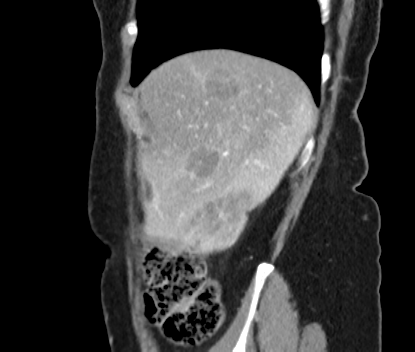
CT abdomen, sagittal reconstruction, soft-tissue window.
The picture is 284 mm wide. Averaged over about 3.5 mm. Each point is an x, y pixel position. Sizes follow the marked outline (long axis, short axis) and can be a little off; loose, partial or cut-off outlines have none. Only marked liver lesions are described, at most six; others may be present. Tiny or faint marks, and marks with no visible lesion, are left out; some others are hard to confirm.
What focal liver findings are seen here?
This plane shows at least four marked areas, which belong to at least three liver lesions. (1a) Part in the right liver lobe, subcapsular, at (227, 214). (1b) Round hypoattenuating part, 24 x 22 mm, in the right hepatic lobe, at (202, 162). (2) 23 x 20 mm hypoattenuating lesion in the right liver lobe, at (220, 84). (3) Hypoattenuating lesion, in the right hepatic lobe, at (258, 144). This plane passes near its edge.
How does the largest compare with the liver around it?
Part 1a's attenuation is heterogeneous, from about 65 to 120 HU.